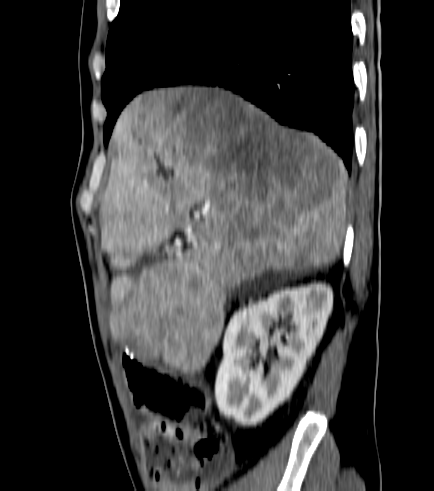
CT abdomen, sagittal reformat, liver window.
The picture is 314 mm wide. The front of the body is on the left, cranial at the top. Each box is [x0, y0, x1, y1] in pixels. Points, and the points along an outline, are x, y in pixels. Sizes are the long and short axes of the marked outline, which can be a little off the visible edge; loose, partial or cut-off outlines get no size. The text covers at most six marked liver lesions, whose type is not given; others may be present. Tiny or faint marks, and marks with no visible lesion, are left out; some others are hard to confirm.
On this image: This plane shows at least three marked liver lesions. (1) Large hypoattenuating lesion, in the right lobe, abutting the liver capsule, at (261, 179). (2) Mildly hypoattenuating focal lesion in the right liver lobe, at (301, 259). (3) 1.4 x 1.2 cm faintly hypoattenuating focal lesion in the right hepatic lobe, outline 189,277 200,277 200,279 202,280 202,290 200,290 199,293 191,293 191,291 188,290 187,280 189,279. Lesion 1's attenuation is about 50 HU; the adjacent liver is about 75 HU. It may consist of adjoining lesions.
Impression: Multiple liver lesions in the right lobe. All are hypoattenuating to the liver.